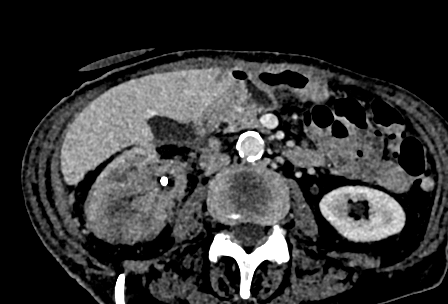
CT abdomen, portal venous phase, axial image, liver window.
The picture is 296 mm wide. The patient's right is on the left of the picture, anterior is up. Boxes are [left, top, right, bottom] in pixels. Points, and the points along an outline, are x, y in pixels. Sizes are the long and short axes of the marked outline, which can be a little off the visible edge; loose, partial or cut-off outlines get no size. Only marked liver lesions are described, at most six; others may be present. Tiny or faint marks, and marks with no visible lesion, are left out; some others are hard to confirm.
Findings: A hypoattenuating lesion is seen in the left liver lobe. Location on the image: (220, 76).
Summary: Hypoattenuating lesion in the left liver lobe.